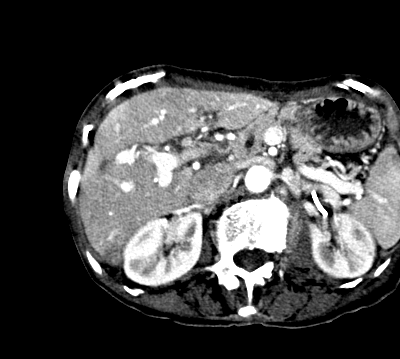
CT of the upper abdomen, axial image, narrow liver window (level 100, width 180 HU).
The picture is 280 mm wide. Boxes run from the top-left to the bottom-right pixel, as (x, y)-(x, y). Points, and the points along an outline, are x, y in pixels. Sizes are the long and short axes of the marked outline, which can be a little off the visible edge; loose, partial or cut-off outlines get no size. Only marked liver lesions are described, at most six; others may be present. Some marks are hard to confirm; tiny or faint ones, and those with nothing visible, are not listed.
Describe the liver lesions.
Hypoattenuating lesion in the right lobe, about 0.9 x 0.6 cm.
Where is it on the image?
It lies within (99, 160)-(108, 171).